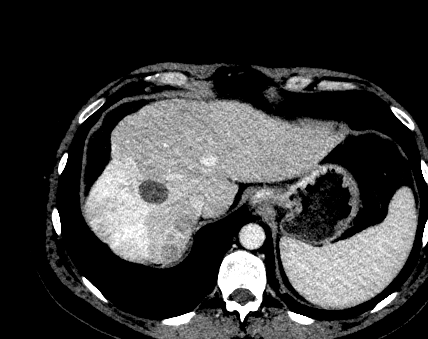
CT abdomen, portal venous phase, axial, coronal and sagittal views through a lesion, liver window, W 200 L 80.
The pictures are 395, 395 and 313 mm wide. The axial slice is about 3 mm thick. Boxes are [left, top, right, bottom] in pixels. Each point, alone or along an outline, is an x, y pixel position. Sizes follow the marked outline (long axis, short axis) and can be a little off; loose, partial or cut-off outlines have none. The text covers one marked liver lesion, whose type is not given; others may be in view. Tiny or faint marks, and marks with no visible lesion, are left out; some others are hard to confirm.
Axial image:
There is an ovoid poorly enhancing, hypoattenuating lesion in the right lobe, measuring about 28 x 21 mm. Its attenuation is about 45 HU; the adjacent liver is about 125 HU. It is well circumscribed. Location on the image: [139, 180, 167, 203].
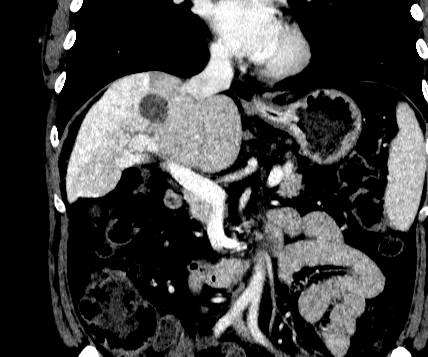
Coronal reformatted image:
31 x 26 mm. Position: [139, 93, 167, 123].
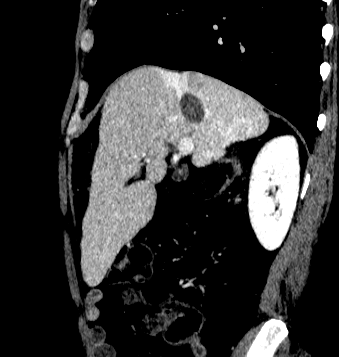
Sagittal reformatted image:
31 x 20 mm. Location on the image: [180, 92, 204, 123].
IMPRESSION: The lesion is 2.7 x 2.3 x 2.9 cm in extent (transverse x anteroposterior x craniocaudal), about 8.9 mL.